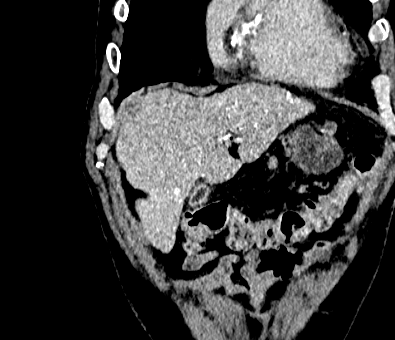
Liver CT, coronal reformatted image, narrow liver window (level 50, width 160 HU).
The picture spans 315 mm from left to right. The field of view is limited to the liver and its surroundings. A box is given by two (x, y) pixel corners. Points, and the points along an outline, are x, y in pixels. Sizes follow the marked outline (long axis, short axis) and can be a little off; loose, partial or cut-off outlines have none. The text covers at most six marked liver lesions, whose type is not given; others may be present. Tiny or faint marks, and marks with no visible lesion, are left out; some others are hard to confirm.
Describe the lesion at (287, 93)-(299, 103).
Slightly hyperattenuating lesion in the left hepatic lobe, abutting the liver capsule, about 12 x 9 mm. It measures about 85 HU against about 75 HU in the liver around it.
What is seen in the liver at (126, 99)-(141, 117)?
Round hypoattenuating lesion in the liver, about 15 x 13 mm. It is hypoattenuating to the liver parenchyma by about 25 HU (50 versus 75 HU).